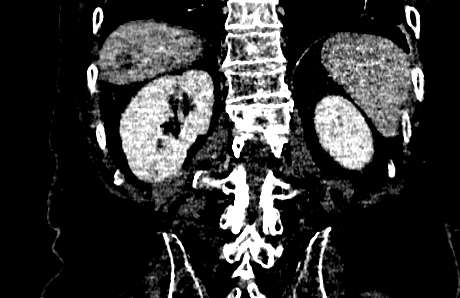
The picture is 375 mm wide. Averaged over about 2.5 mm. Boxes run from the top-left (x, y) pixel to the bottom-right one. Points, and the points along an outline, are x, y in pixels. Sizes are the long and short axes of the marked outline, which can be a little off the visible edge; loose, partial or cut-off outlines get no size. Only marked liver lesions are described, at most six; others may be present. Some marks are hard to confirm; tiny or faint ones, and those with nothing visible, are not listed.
Portal venous abdominal CT, coronal reconstruction, liver window.
- Findings: This plane shows a rounded poorly enhancing, hypoattenuating focal lesion in the right lobe, about 17 x 16 mm.
- Appearance: It is hypoattenuating to the liver parenchyma by about 45 HU (45 versus 90 HU).
- Position: Its outline runs through 126,50 129,50 136,56 136,62 134,67 130,69 121,68 117,62 117,55 122,52 125,52.
- Impression: Rounded poorly enhancing, hypoattenuating focal lesion in the right lobe, 1.7 cm on this plane.